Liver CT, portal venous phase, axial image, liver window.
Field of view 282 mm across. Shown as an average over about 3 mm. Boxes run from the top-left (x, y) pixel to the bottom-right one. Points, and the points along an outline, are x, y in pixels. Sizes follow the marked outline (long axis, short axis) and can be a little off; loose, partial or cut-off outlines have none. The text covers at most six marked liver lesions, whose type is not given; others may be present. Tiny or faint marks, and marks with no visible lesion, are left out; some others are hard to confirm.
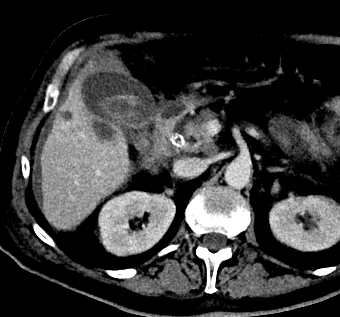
FINDINGS: There are at least three marked areas on this slice; they are parts of at least two liver lesions. (1a) Hypoattenuating, poorly enhancing part in the right lobe, at (106, 129). This slice passes near its lower end. (1b) Hypoattenuating, poorly enhancing part, in the liver, at (103, 61). It is larger on the slices above. (2) 1.1 x 0.9 cm hypoattenuating focal lesion in the right lobe, outline 65,110 69,111 72,115 71,118 68,120 65,120 60,116 60,112. Part 1a measures about 40 HU against about 90 HU in the liver around it.
Impression: Multiple liver lesions. All are hypoattenuating to the liver.